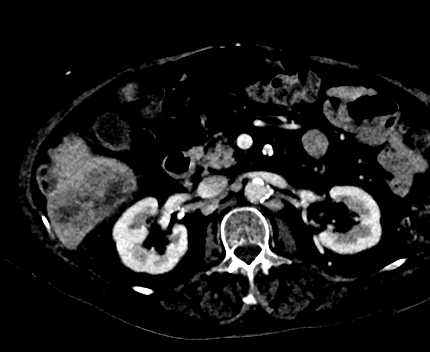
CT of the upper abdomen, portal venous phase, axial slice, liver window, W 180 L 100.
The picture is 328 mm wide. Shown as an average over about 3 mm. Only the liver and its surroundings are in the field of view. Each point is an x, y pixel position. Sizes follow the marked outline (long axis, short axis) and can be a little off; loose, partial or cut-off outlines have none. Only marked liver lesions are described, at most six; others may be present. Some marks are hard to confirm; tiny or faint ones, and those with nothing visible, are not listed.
FINDINGS: This slice shows a large hypoattenuating lesion in the right lobe. It is larger on the slices above. It is hypoattenuating to the liver parenchyma by about 30 HU (70 versus 100 HU). It shows heterogeneous contrast enhancement, from about 40 to 95 HU. Location on the image: (104, 188).
Conclusion: Large hypoattenuating lesion in the right lobe.